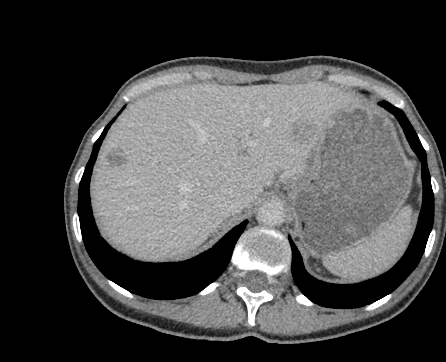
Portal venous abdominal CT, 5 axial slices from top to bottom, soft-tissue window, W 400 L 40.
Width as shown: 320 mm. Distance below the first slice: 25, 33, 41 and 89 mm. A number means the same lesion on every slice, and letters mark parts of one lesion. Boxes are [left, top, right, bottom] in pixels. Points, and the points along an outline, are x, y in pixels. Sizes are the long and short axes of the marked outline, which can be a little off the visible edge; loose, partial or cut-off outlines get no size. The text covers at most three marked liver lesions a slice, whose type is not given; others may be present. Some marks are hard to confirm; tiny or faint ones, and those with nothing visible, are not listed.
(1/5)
Two focal liver lesions are marked on this slice. (1) Hypoattenuating focal lesion, 20 x 18 mm, in the left hepatic lobe, within [289, 121, 315, 145]. (2) Hypoattenuating, poorly enhancing focal lesion, 15 x 14 mm, in the right liver lobe, within [106, 148, 126, 166]. Lesion 1 is hypoattenuating to the liver parenchyma by about 25 HU (70 versus 95 HU).
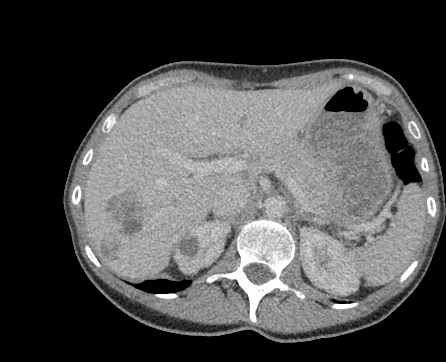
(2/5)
One marked liver lesion appears as two separate parts on this slice. (3a) Round poorly enhancing, hypoattenuating part, 34 x 30 mm, in the right hepatic lobe, within [106, 189, 147, 235]. (3b) 16 x 13 mm poorly enhancing, hypoattenuating part in the right lobe, toward the back, within [100, 236, 119, 256]. Part 3a's attenuation is about 55 HU; the adjacent liver is about 100 HU.
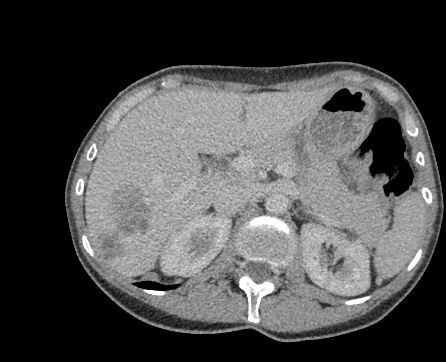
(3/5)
(3) Lobulated poorly enhancing, hypoattenuating mass lesion in the right hepatic lobe, about 57 x 32 mm overall. It measures about 60 HU against about 100 HU in the liver around it. Its outline is notched, as when neighboring lesions touch. It lies within [96, 184, 150, 257].
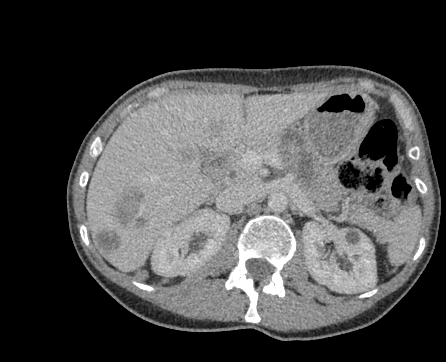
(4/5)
There are four marked areas on this slice; they are parts of two liver lesions. (3a) 30 x 23 mm ovoid hypoattenuating part in the right hepatic lobe, within [113, 187, 147, 227]. (3b) 19 x 17 mm rounded hypoattenuating, poorly enhancing part in the right hepatic lobe, posteriorly, within [95, 231, 120, 253]. (4a) Rounded hypoattenuating part, 14 x 13 mm, in the liver, within [208, 120, 224, 137]. Part 3a measures about 60 HU against about 100 HU in the liver around it.
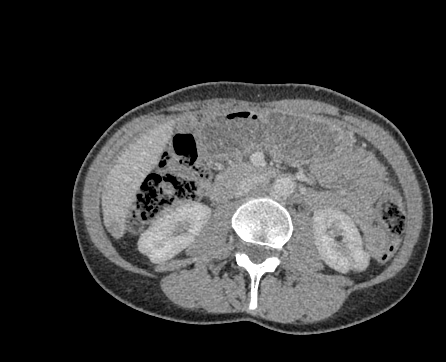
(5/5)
(5) An ovoid hypoattenuating, poorly enhancing lesion is seen in the right hepatic lobe, posteriorly; it measures about 10 x 7 mm on this slice. It is hypoattenuating to the liver parenchyma by about 40 HU (60 versus 100 HU). Location on the image: [108, 220, 120, 231].
IMPRESSION: These slices show five marked liver lesions in both lobes. The largest has a longest axial diameter of 57 mm over all slices, spans 42 mm from top to bottom and holds about 27 mL.